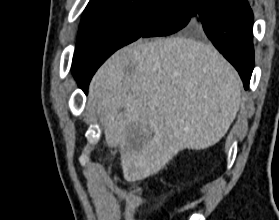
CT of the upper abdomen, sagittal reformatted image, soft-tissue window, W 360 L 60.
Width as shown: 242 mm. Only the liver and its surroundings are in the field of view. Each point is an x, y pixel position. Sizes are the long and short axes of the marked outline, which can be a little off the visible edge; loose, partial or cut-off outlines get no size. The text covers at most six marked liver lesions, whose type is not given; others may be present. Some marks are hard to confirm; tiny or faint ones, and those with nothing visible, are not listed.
On this image: There are at least four marked areas on this plane; they are parts of at least two liver lesions. (1a) 3.7 x 2.6 cm hypoattenuating part in the right liver lobe, at (138, 133). (2) 1.3 x 1.1 cm round hypoattenuating lesion in the right liver lobe, at (129, 68). (1b) Hypoattenuating part, in the right lobe, at (132, 168). (1c) Hypoattenuating part in the right liver lobe, at (121, 110). Part 1a is hypoattenuating to the liver parenchyma by about 30 HU (50 versus 80 HU).
Summary: Multiple liver lesions in the right lobe, up to 3.7 cm here. All are hypoattenuating to the liver.